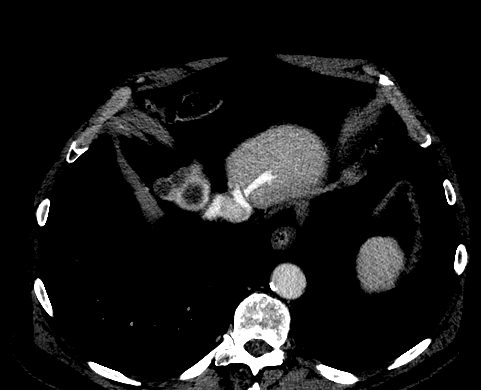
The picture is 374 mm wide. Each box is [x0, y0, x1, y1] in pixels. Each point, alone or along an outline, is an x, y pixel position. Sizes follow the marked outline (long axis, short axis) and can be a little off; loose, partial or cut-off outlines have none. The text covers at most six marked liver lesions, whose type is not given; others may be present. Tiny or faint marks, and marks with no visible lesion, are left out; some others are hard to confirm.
CT abdomen, portal venous phase, transverse slice, narrow liver window (level 120, width 200 HU).
Findings: Lobulated hypoattenuating mass in the liver, abutting the liver capsule. It is larger on the slices below. It measures about 60 HU against about 130 HU in the liver around it. It is partially enhancing, ranging from about 35 to 115 HU. It may consist of adjoining lesions. Location on the image: (191, 192).
Summary: Lobulated hypoattenuating mass in the liver on this slice.